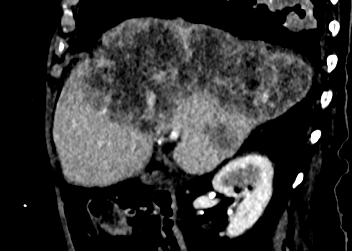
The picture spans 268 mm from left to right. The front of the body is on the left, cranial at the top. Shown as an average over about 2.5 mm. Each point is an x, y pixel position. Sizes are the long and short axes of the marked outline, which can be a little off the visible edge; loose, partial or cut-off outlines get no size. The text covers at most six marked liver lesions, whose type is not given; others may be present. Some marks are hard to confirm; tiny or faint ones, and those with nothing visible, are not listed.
Portal venous liver CT, sagittal reformatted image, liver window, W 180 L 100.
Description: One marked liver lesion appears as two separate parts on this plane. (1a) Large lobulated hypoattenuating part, mainly in the right lobe, subcapsular, at (138, 73). (1b) 2.4 x 1.5 cm hypoattenuating part in the right lobe, at (220, 138). Part 1a measures about 60 HU against about 110 HU in the liver around it. It is partially enhancing, ranging from about 30 to 95 HU. It may consist of adjoining lesions.